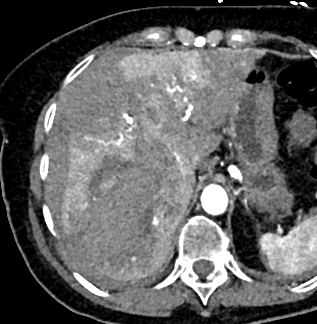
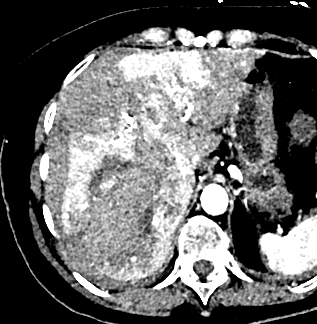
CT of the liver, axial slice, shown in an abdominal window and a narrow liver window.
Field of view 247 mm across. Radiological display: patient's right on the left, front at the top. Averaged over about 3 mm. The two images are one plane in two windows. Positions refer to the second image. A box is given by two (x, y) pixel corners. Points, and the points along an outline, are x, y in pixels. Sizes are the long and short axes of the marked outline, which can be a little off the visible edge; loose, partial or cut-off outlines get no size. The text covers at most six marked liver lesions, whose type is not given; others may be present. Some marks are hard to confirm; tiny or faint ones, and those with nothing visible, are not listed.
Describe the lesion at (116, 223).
Large mildly hypoattenuating mass lesion mainly in the right lobe. It is hypoattenuating to the liver parenchyma by about 15 HU (70 versus 85 HU).
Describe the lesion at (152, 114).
Oval hypoattenuating lesion in the liver, about 1.2 x 0.7 cm. Its attenuation is about 60 HU; the adjacent liver is about 100 HU.